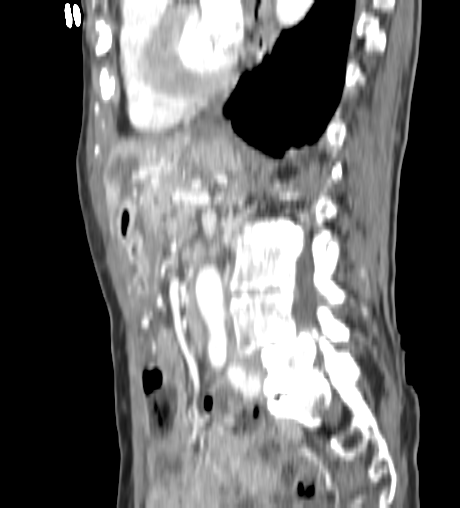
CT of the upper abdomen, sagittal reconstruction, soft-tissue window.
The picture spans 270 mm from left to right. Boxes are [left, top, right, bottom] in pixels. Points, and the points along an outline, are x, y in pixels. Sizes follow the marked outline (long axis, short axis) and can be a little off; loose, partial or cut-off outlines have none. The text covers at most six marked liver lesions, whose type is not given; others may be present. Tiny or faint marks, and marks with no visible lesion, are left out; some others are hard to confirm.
Hypoattenuating lesion in the left hepatic lobe. Its attenuation is about 55 HU; the adjacent liver is about 135 HU. It lies at (123, 172).